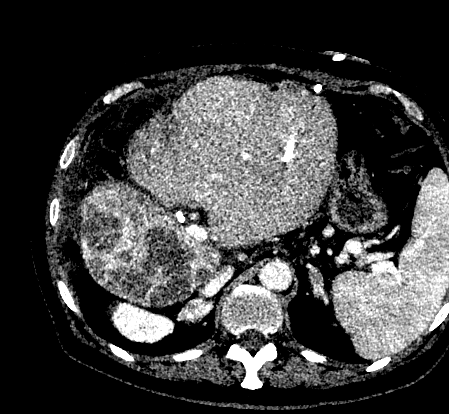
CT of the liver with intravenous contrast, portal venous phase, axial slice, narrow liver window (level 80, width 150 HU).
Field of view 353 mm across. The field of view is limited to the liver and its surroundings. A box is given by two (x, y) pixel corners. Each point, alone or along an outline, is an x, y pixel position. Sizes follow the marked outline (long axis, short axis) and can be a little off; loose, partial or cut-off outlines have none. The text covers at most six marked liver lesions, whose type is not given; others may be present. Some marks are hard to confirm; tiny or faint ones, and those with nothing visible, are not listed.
Findings: At least two marked liver lesions are seen on this slice. (1) Large hypoattenuating lesion, mainly in the right lobe, subcapsular, at (130, 243). (2) Hypoattenuating, poorly enhancing lesion in the left lobe, subcapsular, at (292, 86). Lesion 1 is hypoattenuating to the liver parenchyma by about 25 HU (75 versus 100 HU). It enhances only in part, measuring from about 35 to 120 HU.
Summary: Multiple liver lesions in both lobes.